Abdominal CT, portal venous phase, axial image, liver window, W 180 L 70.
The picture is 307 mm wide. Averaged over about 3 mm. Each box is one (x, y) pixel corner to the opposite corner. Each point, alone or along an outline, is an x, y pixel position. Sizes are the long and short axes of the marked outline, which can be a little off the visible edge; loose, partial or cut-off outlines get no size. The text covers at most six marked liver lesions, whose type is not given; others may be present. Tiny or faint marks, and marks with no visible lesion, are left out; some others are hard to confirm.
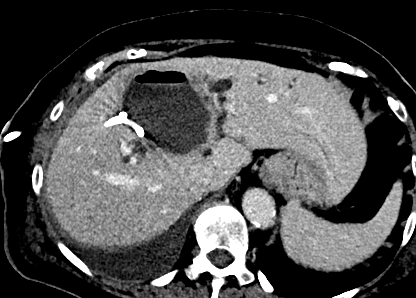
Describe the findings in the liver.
Hypoattenuating focal lesion in the liver, about 82 x 49 mm.
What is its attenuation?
Its attenuation is about 20 HU; the adjacent liver is about 85 HU. Its attenuation is heterogeneous. It is well circumscribed. A markedly hyperattenuating focus of over 1000 HU lies within it at (123, 112).
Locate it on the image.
Its bounding box is (120, 70) to (212, 156).